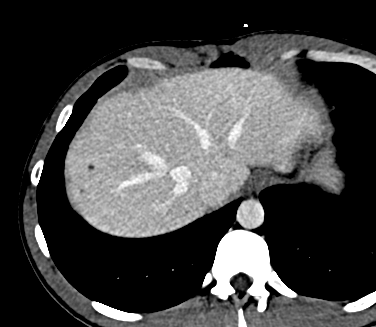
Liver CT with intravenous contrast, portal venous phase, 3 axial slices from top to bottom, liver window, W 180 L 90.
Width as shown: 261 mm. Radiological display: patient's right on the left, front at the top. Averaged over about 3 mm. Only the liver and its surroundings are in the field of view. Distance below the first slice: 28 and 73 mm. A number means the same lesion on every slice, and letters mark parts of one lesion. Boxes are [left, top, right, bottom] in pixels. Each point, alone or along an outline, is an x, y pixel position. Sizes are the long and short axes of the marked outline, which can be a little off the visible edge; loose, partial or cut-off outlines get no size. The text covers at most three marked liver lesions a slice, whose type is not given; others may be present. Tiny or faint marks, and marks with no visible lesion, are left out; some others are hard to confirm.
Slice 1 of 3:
(1) There is a hypoattenuating lesion in the right lobe, measuring about 0.5 cm. It is too small to characterize. Location on the image: [88, 164, 94, 170].
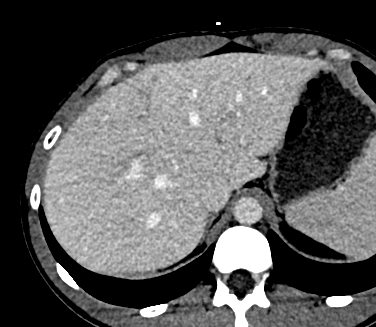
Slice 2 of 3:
No liver lesion is outlined on this slice. The liver measures about 120 HU.
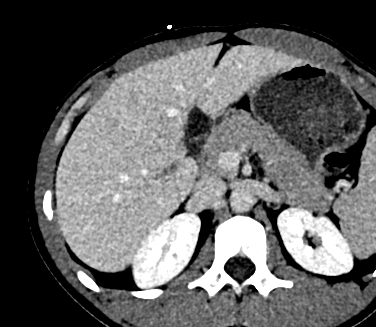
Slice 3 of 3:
No focal liver lesion is marked on this slice. Liver attenuation is about 120 HU.
Summary: One liver lesion is marked in the scan in the right lobe.